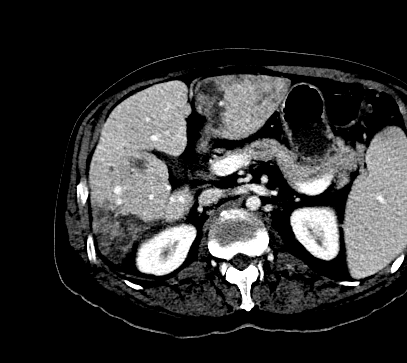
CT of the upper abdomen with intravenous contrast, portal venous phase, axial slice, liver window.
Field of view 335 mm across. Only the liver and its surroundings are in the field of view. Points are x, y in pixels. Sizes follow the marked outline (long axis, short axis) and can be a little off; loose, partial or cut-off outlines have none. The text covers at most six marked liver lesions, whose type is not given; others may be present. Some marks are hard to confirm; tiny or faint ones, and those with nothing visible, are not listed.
There are three marked areas on this slice; they are parts of two liver lesions. (1a) Poorly enhancing, hypoattenuating part in the right lobe, subcapsular, at (115, 232). This slice passes near its lower end. (2) Ovoid hypoattenuating, poorly enhancing mass lesion, 4.0 x 2.2 cm, mostly in the left hepatic lobe, at (209, 96). (1b) Oval hypoattenuating part, in the right hepatic lobe, at (139, 164). It is larger on the slices above. Part 1a's attenuation is about 55 HU; the adjacent liver is about 110 HU.